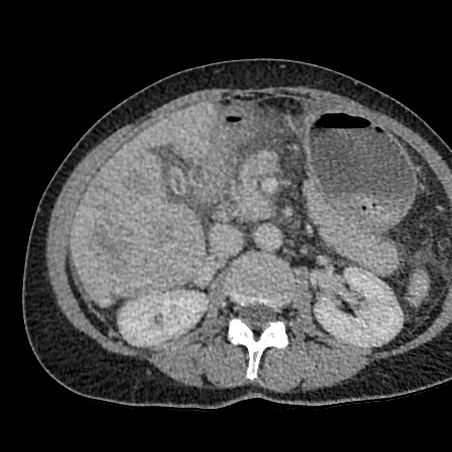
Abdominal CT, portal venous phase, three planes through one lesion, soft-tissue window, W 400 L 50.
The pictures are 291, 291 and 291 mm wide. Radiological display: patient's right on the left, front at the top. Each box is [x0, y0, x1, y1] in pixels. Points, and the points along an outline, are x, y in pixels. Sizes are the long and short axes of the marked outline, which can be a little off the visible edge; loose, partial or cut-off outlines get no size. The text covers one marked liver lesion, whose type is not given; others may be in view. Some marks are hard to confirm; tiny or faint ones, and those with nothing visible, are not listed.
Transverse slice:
A mildly hypoattenuating lesion is seen in the right liver lobe. Its attenuation is about 75 HU; the adjacent liver is about 90 HU. It lies at (161, 234).
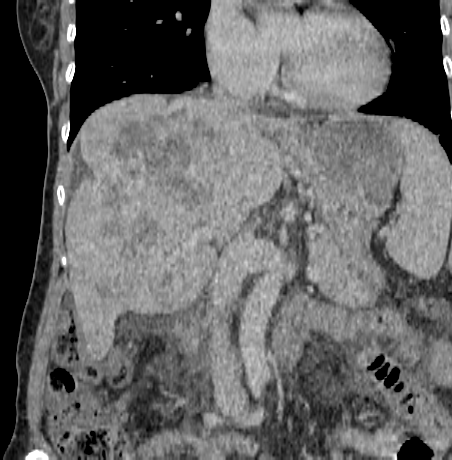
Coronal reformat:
Position: (162, 288).
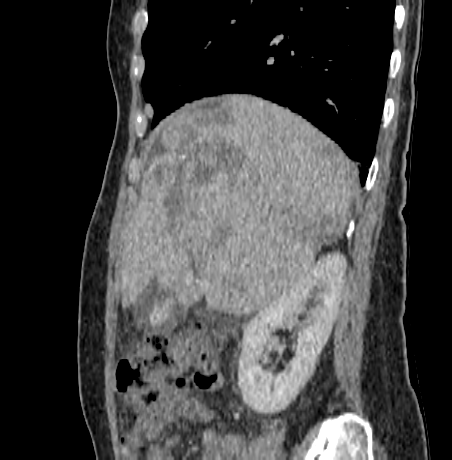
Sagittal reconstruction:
It lies at (234, 287).
IMPRESSION: Mildly hypoattenuating lesion in the right liver lobe.